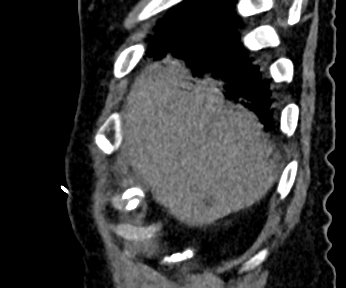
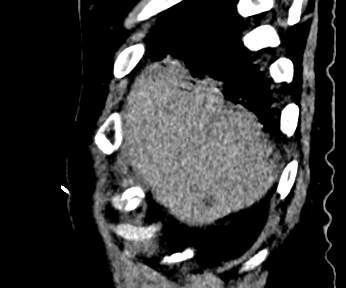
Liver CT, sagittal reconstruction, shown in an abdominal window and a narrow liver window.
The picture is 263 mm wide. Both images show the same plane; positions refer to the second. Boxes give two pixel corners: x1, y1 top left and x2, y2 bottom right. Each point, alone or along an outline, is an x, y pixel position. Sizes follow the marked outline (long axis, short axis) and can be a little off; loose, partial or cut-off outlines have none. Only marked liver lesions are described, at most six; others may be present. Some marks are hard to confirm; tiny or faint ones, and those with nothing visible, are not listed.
Findings: There is a rounded lesion in the right hepatic lobe, measuring about 10 by 9 mm. It lies within x1=203 y1=196 x2=214 y2=207.
Impression: Rounded lesion in the right hepatic lobe, up to 1.0 cm here.